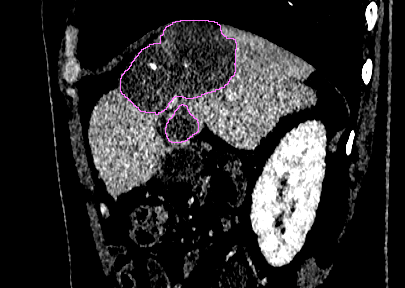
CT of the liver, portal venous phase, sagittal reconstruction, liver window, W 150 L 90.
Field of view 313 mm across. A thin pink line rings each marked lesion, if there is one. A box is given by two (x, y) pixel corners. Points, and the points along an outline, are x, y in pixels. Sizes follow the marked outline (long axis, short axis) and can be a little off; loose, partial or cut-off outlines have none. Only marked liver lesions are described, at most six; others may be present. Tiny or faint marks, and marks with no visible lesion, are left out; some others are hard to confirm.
One marked liver lesion appears as two separate parts on this plane. (1a) 9.6 x 5.9 cm hypoattenuating, poorly enhancing part mostly in the right hepatic lobe, subcapsular, at (194, 58). (1b) Hypoattenuating, poorly enhancing part, 2.9 x 2.3 cm, in the right hepatic lobe, at (182, 125). Part 1a's attenuation is about 40 HU; the adjacent liver is about 90 HU.